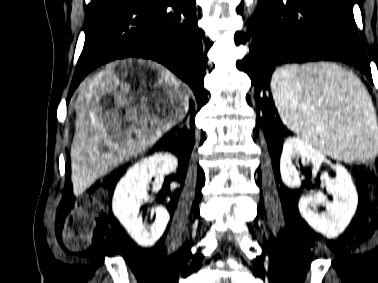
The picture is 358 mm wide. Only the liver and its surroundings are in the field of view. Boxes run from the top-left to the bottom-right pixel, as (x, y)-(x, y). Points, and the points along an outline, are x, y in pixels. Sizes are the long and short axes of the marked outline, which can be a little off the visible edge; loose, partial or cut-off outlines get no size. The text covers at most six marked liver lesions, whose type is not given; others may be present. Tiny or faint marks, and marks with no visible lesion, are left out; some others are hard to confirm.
Portal venous CT of the liver, coronal reformatted image, narrow liver window (level 80, width 150 HU).
On this image: One marked liver lesion appears as two separate parts on this plane. (1a) 89 x 84 mm hypoattenuating part in the right lobe, subcapsular, outline (121, 59) (142, 59) (158, 65) (168, 80) (180, 84) (185, 89) (186, 107) (182, 117) (173, 124) (156, 130) (147, 138) (131, 138) (123, 145) (117, 145) (109, 140) (102, 120) (94, 107) (94, 91) (99, 87) (109, 89) (118, 83) (112, 73) (112, 65). (1b) 10 x 8 mm round hypoattenuating, poorly enhancing part in the right hepatic lobe, outline (101, 144) (107, 144) (109, 148) (108, 151) (101, 151) (100, 149). Part 1a measures about 60 HU against about 95 HU in the liver around it. It is partially enhancing, ranging from about 25 to 85 HU.